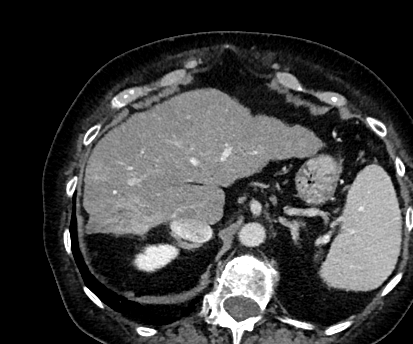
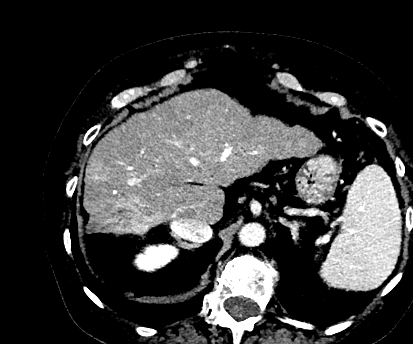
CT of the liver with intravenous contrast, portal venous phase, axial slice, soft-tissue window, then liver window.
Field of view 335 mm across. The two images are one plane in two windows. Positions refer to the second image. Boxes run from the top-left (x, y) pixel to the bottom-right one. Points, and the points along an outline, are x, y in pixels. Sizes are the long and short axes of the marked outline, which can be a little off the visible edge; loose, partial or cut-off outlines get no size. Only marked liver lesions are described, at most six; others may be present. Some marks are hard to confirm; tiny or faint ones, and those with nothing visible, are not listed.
Description: Hypoattenuating lesion in the right lobe, about 11 x 10 mm. It is hypoattenuating to the liver parenchyma by about 20 HU (75 versus 95 HU). It lies within (117, 212) to (129, 223).
Impression: Hypoattenuating lesion, 1.1 cm, in the right lobe.